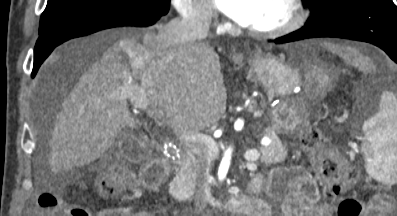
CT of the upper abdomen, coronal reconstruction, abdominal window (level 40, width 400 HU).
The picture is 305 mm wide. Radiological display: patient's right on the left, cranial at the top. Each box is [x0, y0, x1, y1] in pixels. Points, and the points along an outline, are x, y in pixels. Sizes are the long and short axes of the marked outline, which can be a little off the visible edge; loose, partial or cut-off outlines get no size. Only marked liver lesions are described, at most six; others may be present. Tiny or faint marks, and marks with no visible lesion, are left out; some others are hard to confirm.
There is a lesion in the right liver lobe. It lies at (115, 71).